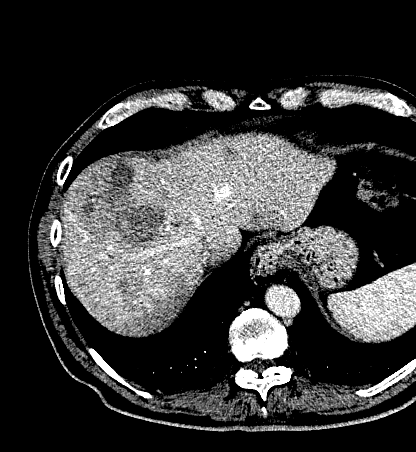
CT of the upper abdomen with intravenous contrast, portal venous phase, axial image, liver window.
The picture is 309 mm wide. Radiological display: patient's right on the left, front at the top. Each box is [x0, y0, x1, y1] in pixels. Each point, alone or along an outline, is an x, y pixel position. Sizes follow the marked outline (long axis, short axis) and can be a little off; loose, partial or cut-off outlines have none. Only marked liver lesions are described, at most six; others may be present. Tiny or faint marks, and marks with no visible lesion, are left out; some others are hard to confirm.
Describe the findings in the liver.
Three marked liver lesions are seen on this slice. (1) Large hypoattenuating, poorly enhancing mass lesion, mainly in the right lobe, at (140, 224). (2) Hypoattenuating lesion, in the left hepatic lobe, at (257, 219). (3) Hypoattenuating focal lesion in the right liver lobe, at (124, 285). This slice passes near its lower end.
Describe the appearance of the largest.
Lesion 1 is hypoattenuating to the liver parenchyma by about 30 HU (60 versus 90 HU). It could be a cluster of lesions or two adjacent lesions that have merged.